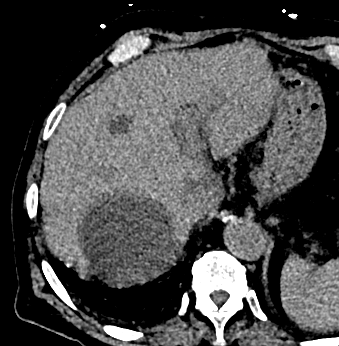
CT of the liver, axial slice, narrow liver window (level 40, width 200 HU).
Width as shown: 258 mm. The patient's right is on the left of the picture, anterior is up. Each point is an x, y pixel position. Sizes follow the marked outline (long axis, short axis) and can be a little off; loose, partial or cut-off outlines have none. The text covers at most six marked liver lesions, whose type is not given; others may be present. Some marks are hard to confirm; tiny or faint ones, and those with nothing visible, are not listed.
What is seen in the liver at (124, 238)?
Round lesion mainly in the right lobe, subcapsular, about 77 by 71 mm.
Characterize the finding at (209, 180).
Lesion in the liver.
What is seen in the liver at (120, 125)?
Focal lesion in the liver, about 20 by 15 mm.